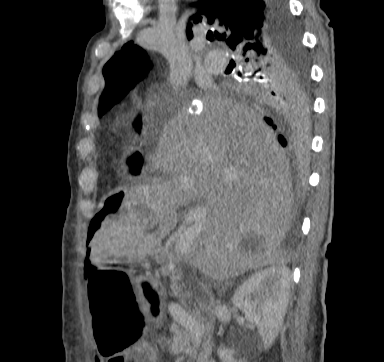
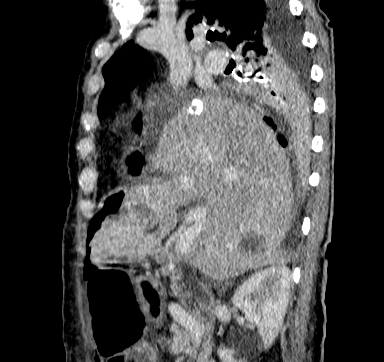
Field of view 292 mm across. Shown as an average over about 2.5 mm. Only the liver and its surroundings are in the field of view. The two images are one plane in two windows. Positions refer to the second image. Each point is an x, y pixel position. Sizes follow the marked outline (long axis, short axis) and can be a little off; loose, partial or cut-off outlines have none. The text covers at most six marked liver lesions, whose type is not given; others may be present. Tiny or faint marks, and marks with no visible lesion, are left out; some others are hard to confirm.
Liver CT, sagittal reformat, soft-tissue window, then liver window.
- Findings: At least two marked liver lesions are seen on this plane. (1) Round hypoattenuating focal lesion, 22 x 20 mm, in the right hepatic lobe, at (252, 243). (2) Hypoattenuating focal lesion, in the liver, at (143, 211).
- Appearance: Lesion 1's attenuation is about 35 HU; the adjacent liver is about 70 HU.
- Impression: Multiple liver lesions.